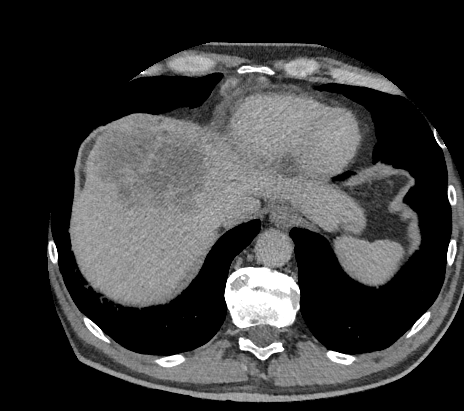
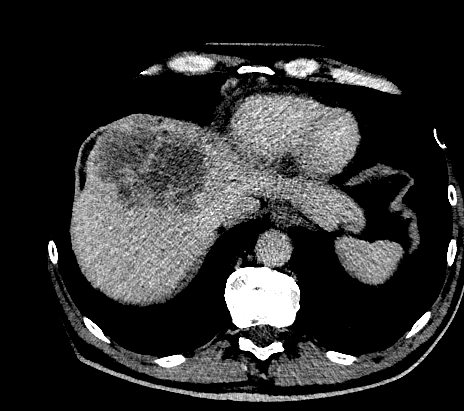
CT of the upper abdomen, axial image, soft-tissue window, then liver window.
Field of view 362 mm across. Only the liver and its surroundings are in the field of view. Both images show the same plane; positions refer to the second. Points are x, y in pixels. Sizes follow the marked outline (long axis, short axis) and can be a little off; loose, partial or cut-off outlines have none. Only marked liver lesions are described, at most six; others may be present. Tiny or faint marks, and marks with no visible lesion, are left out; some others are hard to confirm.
A large hypoattenuating lesion is seen mostly in the right hepatic lobe. It measures about 50 HU against about 80 HU in the liver around it. Location on the image: (166, 170).